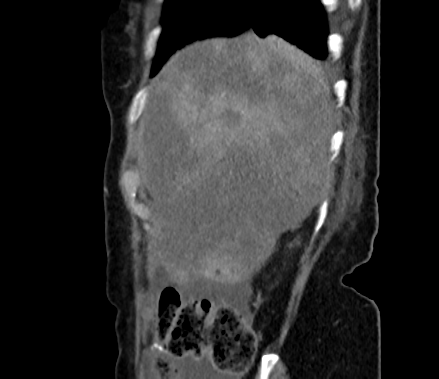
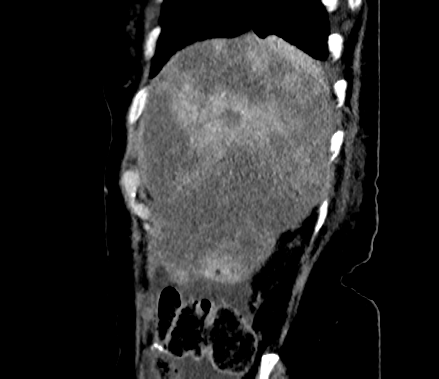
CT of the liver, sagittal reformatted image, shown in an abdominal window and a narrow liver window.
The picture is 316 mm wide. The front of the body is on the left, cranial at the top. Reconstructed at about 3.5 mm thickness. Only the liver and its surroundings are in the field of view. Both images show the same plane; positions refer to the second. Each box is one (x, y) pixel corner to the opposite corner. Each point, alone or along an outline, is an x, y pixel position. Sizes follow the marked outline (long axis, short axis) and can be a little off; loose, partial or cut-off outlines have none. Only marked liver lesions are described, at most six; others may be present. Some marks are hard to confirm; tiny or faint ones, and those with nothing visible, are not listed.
This plane shows three marked areas that join into one lesion outside it. (1a) Large lobulated hypoattenuating part in the right liver lobe, at (236, 204). (1b) Large hypoattenuating part, in the right liver lobe, at (247, 71). (1c) 1.4 x 1.3 cm rounded hypoattenuating part in the right liver lobe, within (223, 110) to (240, 127). Part 1a measures about 30 HU against about 50 HU in the liver around it. It could be a cluster of lesions or two adjacent lesions that have merged.